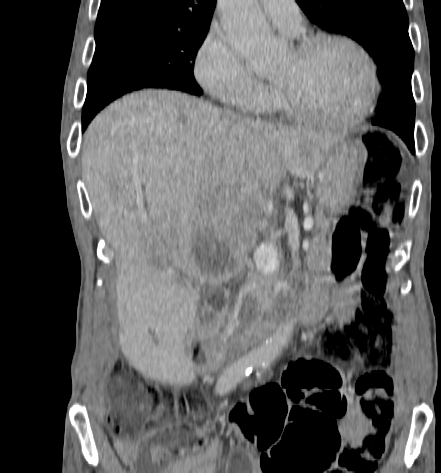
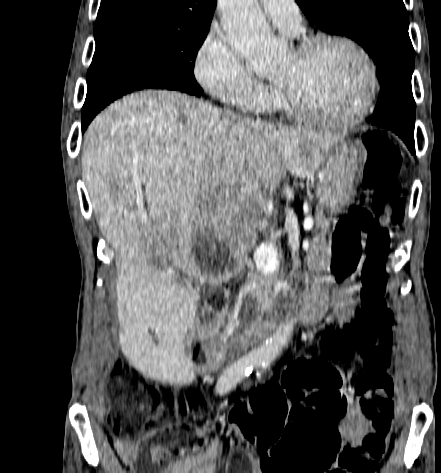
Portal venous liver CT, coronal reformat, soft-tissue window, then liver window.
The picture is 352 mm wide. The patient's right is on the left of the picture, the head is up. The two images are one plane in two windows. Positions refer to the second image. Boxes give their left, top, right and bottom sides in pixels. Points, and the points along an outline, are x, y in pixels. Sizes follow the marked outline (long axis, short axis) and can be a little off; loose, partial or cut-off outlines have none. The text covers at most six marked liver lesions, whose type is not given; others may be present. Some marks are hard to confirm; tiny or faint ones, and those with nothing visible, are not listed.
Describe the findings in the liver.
This plane shows four marked areas, which belong to three liver lesions. (1a) Large lobulated hypoattenuating part in the liver, at (223, 212). (1b) Slightly hypoattenuating part, in the right hepatic lobe, at (161, 243). (2) 23 x 21 mm heterogeneously enhancing lesion in the left hepatic lobe, outline (304, 140) (310, 140) (311, 143) (316, 143) (320, 150) (319, 159) (317, 159) (316, 162) (314, 162) (311, 165) (311, 167) (300, 167) (300, 165) (297, 164) (294, 157) (296, 148) (300, 143) (303, 143). (3) Hypoattenuating focal lesion in the right liver lobe, at (115, 187).
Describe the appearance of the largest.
Part 1a measures about 70 HU against about 90 HU in the liver around it. It enhances only in part, measuring from about 30 to 95 HU. Its outline is notched, as when neighboring lesions touch.